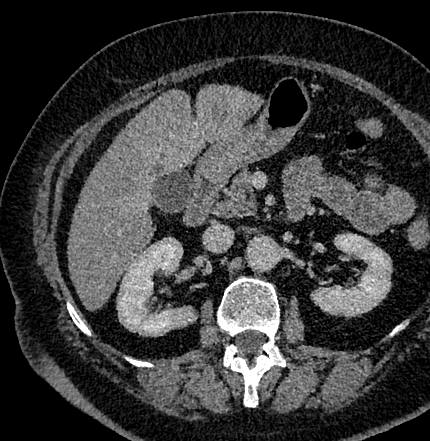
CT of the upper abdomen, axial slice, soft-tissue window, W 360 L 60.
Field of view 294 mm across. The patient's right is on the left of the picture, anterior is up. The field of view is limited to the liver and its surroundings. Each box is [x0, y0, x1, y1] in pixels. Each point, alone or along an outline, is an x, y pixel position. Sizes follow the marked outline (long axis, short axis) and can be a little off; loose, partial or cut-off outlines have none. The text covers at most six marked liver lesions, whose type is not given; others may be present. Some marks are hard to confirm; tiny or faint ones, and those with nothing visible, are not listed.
Two marked liver lesions are seen on this slice. (1) Hypoattenuating lesion, in the left liver lobe, at (219, 112). It is larger on the slices above. (2) Hypoattenuating focal lesion, in the liver, at (158, 169). It is larger on the slices above. Lesion 1 is hypoattenuating to the liver parenchyma by about 20 HU (50 versus 70 HU).